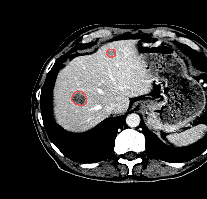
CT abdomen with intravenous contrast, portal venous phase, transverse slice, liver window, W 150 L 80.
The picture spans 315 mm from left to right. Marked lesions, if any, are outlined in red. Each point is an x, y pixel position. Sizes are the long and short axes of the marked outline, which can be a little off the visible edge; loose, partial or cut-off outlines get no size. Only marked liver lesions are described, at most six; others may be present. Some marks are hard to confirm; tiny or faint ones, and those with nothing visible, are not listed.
Two focal liver lesions are marked on this slice. (1) Poorly enhancing, hypoattenuating lesion, 22 by 19 mm, in the right liver lobe, at (79, 98). (2) Hypoattenuating lesion, 12 by 10 mm, in the left lobe, at (111, 53). Lesion 1 measures about 60 HU against about 110 HU in the liver around it.